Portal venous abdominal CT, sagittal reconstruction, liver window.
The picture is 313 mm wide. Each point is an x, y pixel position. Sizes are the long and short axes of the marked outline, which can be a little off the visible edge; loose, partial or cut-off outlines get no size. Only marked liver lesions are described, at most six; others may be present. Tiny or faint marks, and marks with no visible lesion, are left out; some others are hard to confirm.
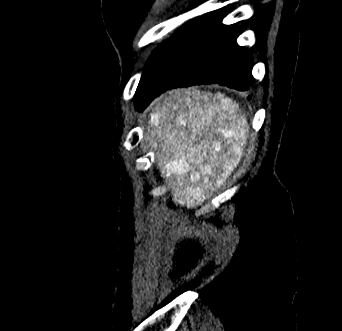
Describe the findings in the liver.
A hyperattenuating focal lesion is seen in the right hepatic lobe; it measures about 1.7 x 1.2 cm on this plane.
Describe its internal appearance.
It measures about 155 HU against about 105 HU in the liver around it.